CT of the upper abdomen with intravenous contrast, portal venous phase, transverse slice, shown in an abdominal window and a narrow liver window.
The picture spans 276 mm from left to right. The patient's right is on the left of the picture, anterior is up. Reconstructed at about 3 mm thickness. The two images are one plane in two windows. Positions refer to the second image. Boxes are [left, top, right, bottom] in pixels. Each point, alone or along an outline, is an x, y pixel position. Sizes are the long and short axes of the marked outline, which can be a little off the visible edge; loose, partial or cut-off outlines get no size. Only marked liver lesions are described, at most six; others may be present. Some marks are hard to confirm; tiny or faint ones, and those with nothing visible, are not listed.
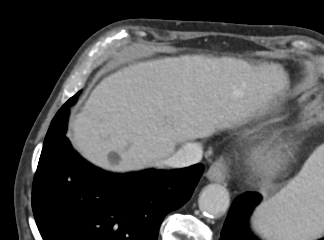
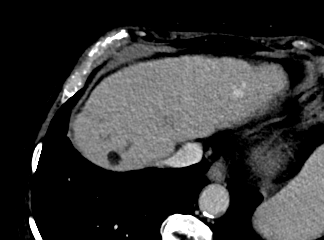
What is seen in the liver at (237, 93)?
Hyperattenuating focal lesion in the liver.
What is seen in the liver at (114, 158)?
Rounded hypoattenuating focal lesion in the liver, about 13 x 11 mm. It is hypoattenuating to the liver parenchyma by about 85 HU (10 versus 95 HU). It is well defined.